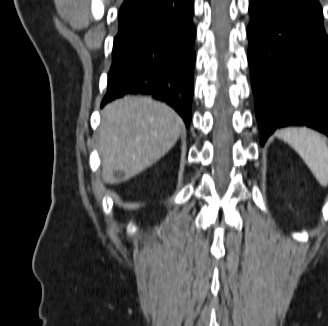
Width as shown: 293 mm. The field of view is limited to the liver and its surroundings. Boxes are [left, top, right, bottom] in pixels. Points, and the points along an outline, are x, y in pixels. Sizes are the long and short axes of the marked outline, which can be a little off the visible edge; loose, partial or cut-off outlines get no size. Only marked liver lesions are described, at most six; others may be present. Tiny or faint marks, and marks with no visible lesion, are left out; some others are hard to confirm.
Portal venous liver CT, coronal reformatted image, soft-tissue window, W 400 L 50.
There is a hypoattenuating lesion in the right liver lobe, measuring about 11 x 9 mm. It is hypoattenuating to the liver parenchyma by about 70 HU (0 versus 70 HU). Its margin is well defined. Outline: 115,170 122,170 124,172 123,178 114,178 113,172.